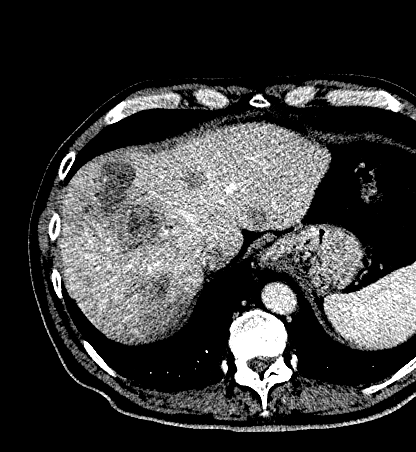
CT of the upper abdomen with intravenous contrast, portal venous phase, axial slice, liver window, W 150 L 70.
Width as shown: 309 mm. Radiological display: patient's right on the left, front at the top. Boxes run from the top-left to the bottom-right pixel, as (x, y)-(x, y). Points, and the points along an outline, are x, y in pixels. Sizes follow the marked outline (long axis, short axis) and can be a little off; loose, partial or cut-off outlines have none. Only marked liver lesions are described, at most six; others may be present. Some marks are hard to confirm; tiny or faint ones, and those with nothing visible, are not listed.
This slice shows five marked areas, which belong to four liver lesions. (1a) Large poorly enhancing, hypoattenuating part mostly in the right hepatic lobe, at (140, 225). (1b) 23 x 19 mm rounded hypoattenuating part in the right liver lobe, within (142, 276)-(169, 302). (2) 15 x 12 mm hypoattenuating focal lesion in the left lobe, within (249, 209)-(266, 227). (3) 15 x 12 mm hypoattenuating lesion in the liver, within (185, 172)-(203, 187). (4) Hypoattenuating, poorly enhancing focal lesion in the liver, at (218, 251). Part 1a is hypoattenuating to the liver parenchyma by about 35 HU (55 versus 90 HU). Its outline is notched, as when neighboring lesions touch.